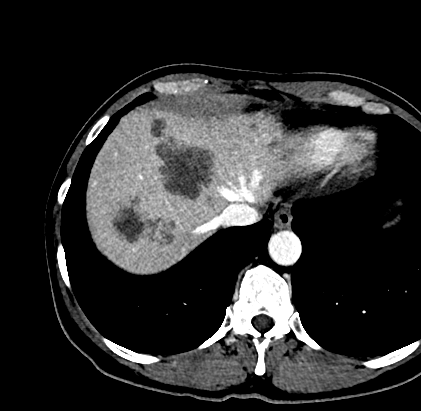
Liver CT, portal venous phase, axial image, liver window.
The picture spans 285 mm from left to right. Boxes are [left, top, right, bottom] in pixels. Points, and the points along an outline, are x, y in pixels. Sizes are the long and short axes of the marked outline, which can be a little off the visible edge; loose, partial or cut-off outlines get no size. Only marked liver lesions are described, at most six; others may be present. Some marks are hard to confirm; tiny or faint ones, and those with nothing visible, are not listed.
Four focal liver lesions are marked on this slice. (1) 45 x 39 mm round poorly enhancing, hypoattenuating mass in the liver, within [155, 140, 212, 198]. (2) Hypoattenuating, poorly enhancing lesion, in the right hepatic lobe, at (128, 222). (3) Poorly enhancing, hypoattenuating lesion, 12 x 10 mm, in the liver, within [151, 119, 165, 136]. (4) Hypoattenuating lesion, in the left hepatic lobe, at (285, 153). It is larger on the slices below. Lesion 1's attenuation is about 55 HU; the adjacent liver is about 115 HU.